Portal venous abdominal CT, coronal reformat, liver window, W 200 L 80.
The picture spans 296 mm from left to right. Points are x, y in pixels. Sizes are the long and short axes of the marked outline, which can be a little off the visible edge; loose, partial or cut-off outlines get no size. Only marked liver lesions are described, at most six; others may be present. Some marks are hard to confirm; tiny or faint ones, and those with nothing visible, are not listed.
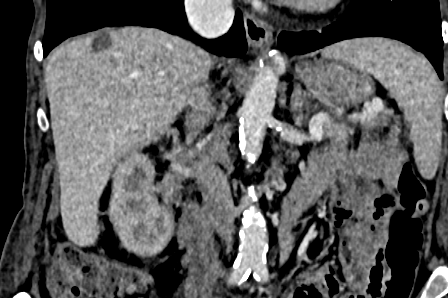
Hypoattenuating, poorly enhancing focal lesion in the right liver lobe, subcapsular, about 17 x 13 mm. It is hypoattenuating to the liver parenchyma by about 50 HU (50 versus 100 HU).